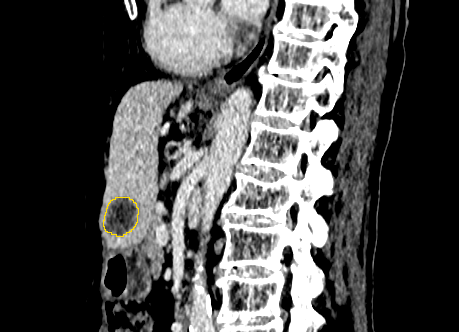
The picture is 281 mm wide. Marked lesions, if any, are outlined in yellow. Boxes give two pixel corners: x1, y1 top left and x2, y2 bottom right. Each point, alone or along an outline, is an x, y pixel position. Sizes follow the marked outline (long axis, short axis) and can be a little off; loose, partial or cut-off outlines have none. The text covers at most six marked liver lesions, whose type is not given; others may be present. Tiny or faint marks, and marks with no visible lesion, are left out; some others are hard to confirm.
CT abdomen, portal venous phase, sagittal reformatted image, liver window.
On this image: A rounded poorly enhancing, hypoattenuating lesion is seen in the left lobe; it measures about 24 x 20 mm on this plane. It measures about 45 HU against about 105 HU in the liver around it.
IMPRESSION: Rounded poorly enhancing, hypoattenuating lesion in the left lobe, up to 2.4 cm here.